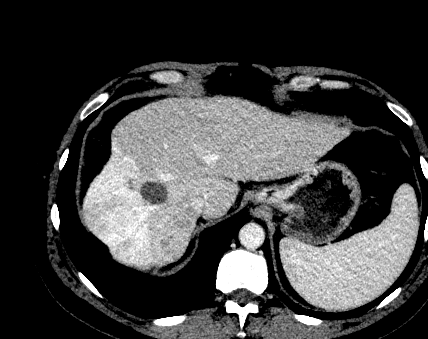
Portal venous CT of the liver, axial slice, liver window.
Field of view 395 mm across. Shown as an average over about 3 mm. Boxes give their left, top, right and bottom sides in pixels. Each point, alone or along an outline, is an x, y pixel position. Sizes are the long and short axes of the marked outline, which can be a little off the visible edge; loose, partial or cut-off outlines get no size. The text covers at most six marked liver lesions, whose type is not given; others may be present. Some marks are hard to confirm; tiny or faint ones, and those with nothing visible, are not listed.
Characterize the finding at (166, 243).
Hypoattenuating lesion in the right liver lobe, toward the back. It is larger on the slices above.
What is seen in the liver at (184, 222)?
Faintly hypoattenuating lesion in the right hepatic lobe, posteriorly. It is hypoattenuating to the liver parenchyma by about 15 HU (100 versus 115 HU).
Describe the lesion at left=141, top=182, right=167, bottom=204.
Hypoattenuating, poorly enhancing focal lesion in the right liver lobe, about 26 by 21 mm. It is hypoattenuating to the liver parenchyma by about 80 HU (45 versus 125 HU). Its margin is well defined.